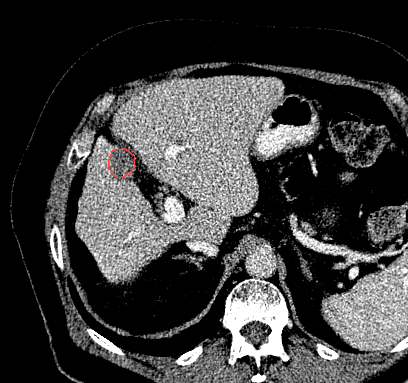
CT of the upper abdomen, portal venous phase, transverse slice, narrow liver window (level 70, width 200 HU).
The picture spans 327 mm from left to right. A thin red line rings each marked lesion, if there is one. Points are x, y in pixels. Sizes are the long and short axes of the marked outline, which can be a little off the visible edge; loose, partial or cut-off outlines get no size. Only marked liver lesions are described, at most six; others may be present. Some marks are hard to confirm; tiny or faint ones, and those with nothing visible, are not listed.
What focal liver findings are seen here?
Poorly enhancing, hypoattenuating lesion in the right lobe, about 2.2 x 2.0 cm.
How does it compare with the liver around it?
It measures about 50 HU against about 95 HU in the liver around it.